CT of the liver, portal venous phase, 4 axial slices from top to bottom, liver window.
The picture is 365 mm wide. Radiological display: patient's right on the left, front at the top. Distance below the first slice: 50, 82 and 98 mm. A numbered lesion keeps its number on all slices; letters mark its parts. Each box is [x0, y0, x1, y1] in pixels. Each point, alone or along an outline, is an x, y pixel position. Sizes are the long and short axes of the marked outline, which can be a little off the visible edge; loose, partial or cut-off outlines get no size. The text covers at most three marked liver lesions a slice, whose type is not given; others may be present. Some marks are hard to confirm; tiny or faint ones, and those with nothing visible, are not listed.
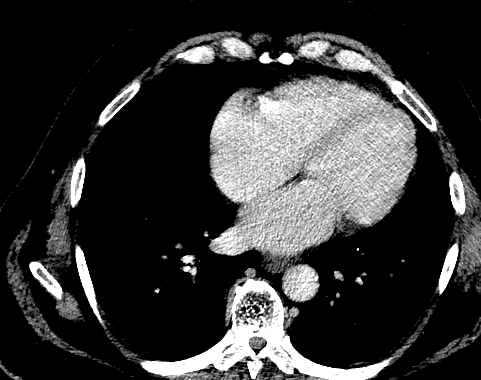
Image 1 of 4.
No marked lesion here.
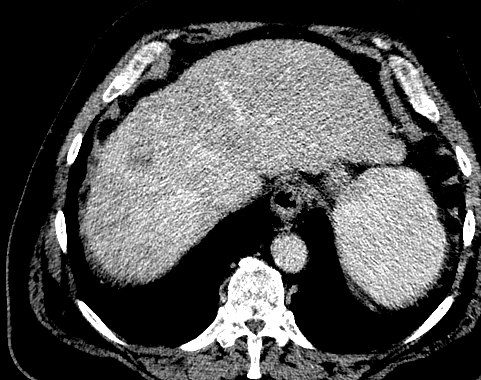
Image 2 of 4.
(1) A rounded hypoattenuating focal lesion is seen mainly in the right lobe; it measures about 2.0 x 1.7 cm on this slice. Its attenuation is about 55 HU; the adjacent liver is about 80 HU. Location on the image: [127, 148, 151, 169].
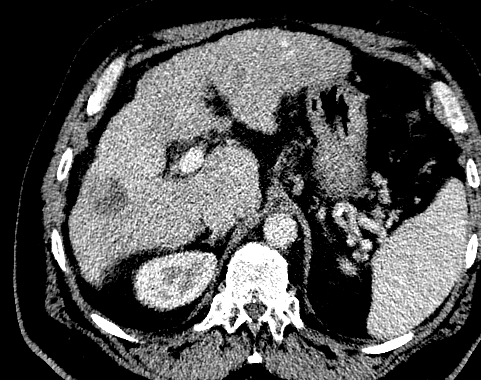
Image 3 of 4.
(2) Hypoattenuating lesion in the right hepatic lobe. It is hypoattenuating to the liver parenchyma by about 25 HU (50 versus 75 HU). Location on the image: (107, 197).
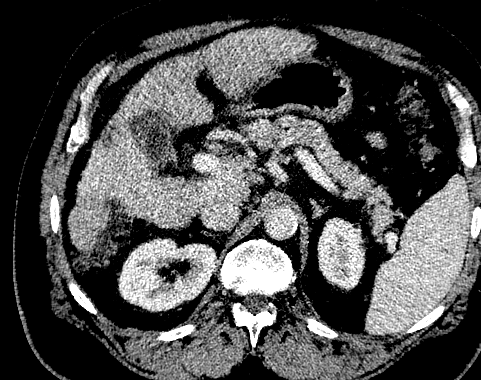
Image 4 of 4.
(3) Hypoattenuating lesion in the right hepatic lobe, about 0.8 x 0.6 cm. At this size it is too small to characterize. Location on the image: [104, 134, 111, 143].
Impression: These slices show three marked liver lesions in the right lobe.